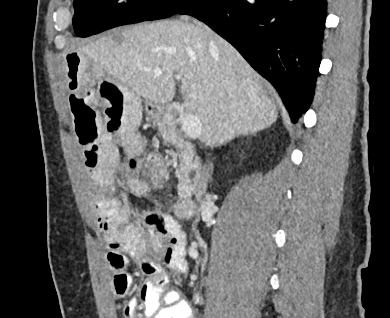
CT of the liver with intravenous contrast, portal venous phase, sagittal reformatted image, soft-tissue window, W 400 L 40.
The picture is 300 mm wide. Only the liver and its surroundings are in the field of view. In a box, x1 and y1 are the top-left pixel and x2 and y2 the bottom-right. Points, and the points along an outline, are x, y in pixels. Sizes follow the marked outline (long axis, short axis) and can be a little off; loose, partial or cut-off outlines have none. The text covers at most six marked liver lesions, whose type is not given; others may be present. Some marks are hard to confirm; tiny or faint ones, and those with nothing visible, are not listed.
Poorly enhancing, hypoattenuating lesion in the liver, abutting the liver capsule, about 11 x 9 mm. It measures about 55 HU against about 110 HU in the liver around it. It lies within x1=111 y1=30 x2=123 y2=43.